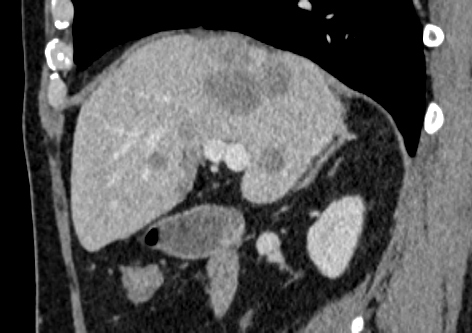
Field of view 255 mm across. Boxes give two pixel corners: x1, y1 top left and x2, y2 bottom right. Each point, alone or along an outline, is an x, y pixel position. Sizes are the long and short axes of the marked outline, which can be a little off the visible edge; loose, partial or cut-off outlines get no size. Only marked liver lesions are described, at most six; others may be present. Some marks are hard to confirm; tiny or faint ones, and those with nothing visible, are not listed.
Portal venous liver CT, sagittal reformatted image, soft-tissue window.
This plane shows six marked liver lesions. (1) Hypoattenuating, poorly enhancing lesion, 48 x 42 mm overall, in the liver, within x1=204 y1=39 x2=291 y2=115. (2) Rounded hypoattenuating, poorly enhancing lesion, 15 x 13 mm, in the right hepatic lobe, within x1=261 y1=148 x2=283 y2=173. (3) Hypoattenuating lesion in the right lobe, abutting the liver capsule, at (190, 159). Only its margin lies in this plane. (4) Round poorly enhancing, hypoattenuating focal lesion, 10 x 10 mm, in the liver, within x1=149 y1=152 x2=166 y2=169. (5) Hypoattenuating lesion, in the liver, at (186, 131). Only its margin lies in this plane. (6) Hypoattenuating lesion, in the liver, abutting the liver capsule, at (181, 189). Lesion 1 is hypoattenuating to the liver parenchyma by about 40 HU (60 versus 100 HU). Its outline is notched, as when neighboring lesions touch.